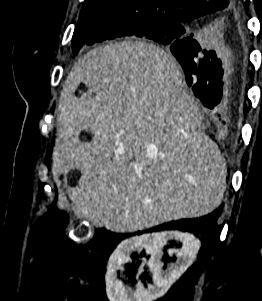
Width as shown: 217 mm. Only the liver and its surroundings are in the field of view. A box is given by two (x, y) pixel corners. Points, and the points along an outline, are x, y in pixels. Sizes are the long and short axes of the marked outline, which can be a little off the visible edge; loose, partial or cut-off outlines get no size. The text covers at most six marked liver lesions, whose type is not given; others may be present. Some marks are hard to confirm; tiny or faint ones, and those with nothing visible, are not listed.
Abdominal CT with intravenous contrast, portal venous phase, sagittal reconstruction, liver window.
- Findings: This plane shows four marked liver lesions. (1) Ovoid hypoattenuating lesion, 1.6 x 1.2 cm, in the liver, within (66, 170)-(80, 186). (2) 1.3 x 0.8 cm hypoattenuating lesion in the liver, within (74, 83)-(86, 97). (3) Hypoattenuating focal lesion, in the right lobe, toward the front, at (85, 136). This plane passes near its edge. (4) 0.6 cm hypoattenuating lesion in the liver, within (59, 175)-(64, 180). Lesion 4 is too small to characterize.
- Appearance: Lesion 1's attenuation is about 5 HU; the adjacent liver is about 85 HU. It is well defined.
- Impression: Four liver lesions, the largest 1.6 cm on this plane. All are hypoattenuating to the liver.